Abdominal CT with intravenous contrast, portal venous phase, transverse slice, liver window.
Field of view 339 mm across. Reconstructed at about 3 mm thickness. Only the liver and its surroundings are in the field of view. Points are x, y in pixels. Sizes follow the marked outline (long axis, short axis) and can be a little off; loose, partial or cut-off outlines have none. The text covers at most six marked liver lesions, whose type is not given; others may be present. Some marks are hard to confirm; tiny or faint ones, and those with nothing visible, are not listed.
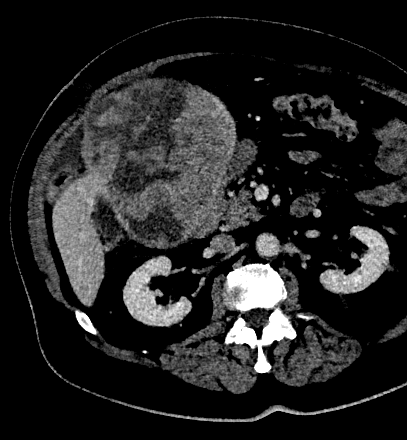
A rounded hypoattenuating lesion is seen in the liver, abutting the liver capsule; it measures about 14.2 x 12.8 cm on this slice. It measures about 55 HU against about 100 HU in the liver around it. It is partially enhancing, ranging from about 15 to 85 HU.